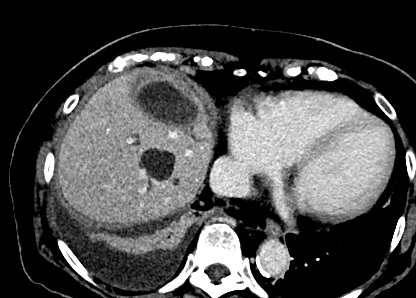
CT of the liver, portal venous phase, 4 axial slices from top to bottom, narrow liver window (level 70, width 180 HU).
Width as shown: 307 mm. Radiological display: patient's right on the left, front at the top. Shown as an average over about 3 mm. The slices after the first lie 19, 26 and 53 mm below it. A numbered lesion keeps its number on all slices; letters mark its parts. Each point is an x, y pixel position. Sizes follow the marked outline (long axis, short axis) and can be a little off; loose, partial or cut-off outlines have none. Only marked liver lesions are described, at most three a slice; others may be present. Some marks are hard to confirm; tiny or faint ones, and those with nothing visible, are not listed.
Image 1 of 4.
At least two marked liver lesions are seen on this slice. (1) Hypoattenuating lesion in the liver, at (164, 100). This slice passes near its upper end. (2) 2.6 x 2.3 cm rounded hypoattenuating focal lesion in the liver, at (158, 164). Lesion 1 measures about 20 HU against about 75 HU in the liver around it.
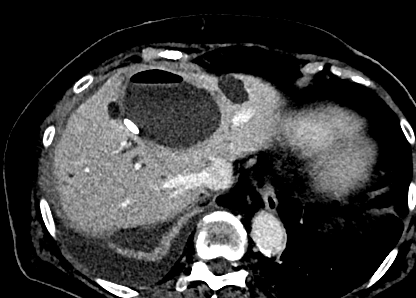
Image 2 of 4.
Three focal liver lesions are marked on this slice. (1) 8.4 x 5.3 cm hypoattenuating focal lesion in the liver, at (178, 113). (3) Oval hypoattenuating lesion, 2.5 x 1.7 cm, in the left lobe, at (232, 88). (4) Hypoattenuating focal lesion, 0.3 cm, in the right hepatic lobe, at (70, 175). Lesion 4 is too small to characterize. Lesion 1 measures about 20 HU against about 85 HU in the liver around it. Its attenuation is heterogeneous.
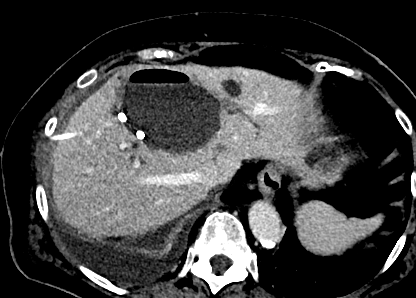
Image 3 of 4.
This slice shows at least two marked liver lesions. (1) Oval hypoattenuating focal lesion, 7.8 x 5.7 cm, in the liver, at (160, 106). (3) 1.5 x 1.2 cm hypoattenuating lesion in the left liver lobe, at (232, 88). Lesion 1's attenuation is about 20 HU; the adjacent liver is about 85 HU. It is heterogeneous.
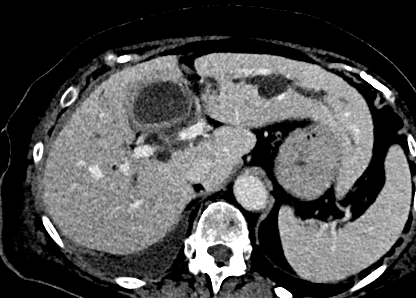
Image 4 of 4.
This slice shows three marked liver lesions. (1) Ovoid hypoattenuating lesion in the liver, at (161, 101). This slice passes near its lower end. (5) Oval hypoattenuating focal lesion, 2.3 x 1.7 cm, in the left hepatic lobe, at (271, 86). (6) 1.1 x 1.0 cm rounded hypoattenuating lesion in the liver, at (164, 155). Lesion 1 is hypoattenuating to the liver parenchyma by about 50 HU (20 versus 70 HU).
IMPRESSION: These slices show six marked liver lesions in both lobes. The largest has a longest axial diameter of 84 mm over all slices, spans 68 mm from top to bottom and holds about 140 mL.